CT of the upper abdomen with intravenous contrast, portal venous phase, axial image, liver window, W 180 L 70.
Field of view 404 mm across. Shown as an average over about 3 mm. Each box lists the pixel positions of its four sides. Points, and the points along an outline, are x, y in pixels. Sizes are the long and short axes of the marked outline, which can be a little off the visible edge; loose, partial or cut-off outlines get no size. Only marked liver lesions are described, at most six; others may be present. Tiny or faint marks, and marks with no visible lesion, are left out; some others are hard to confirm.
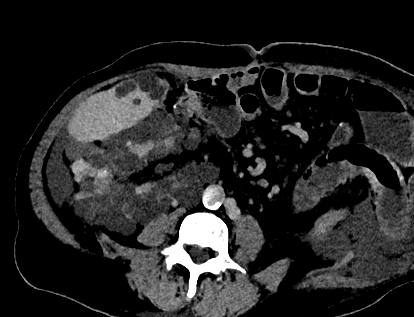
Description: This slice shows three marked areas that join into one lesion outside it. (1a) Oval hypoattenuating part, in the liver, at (151, 85). It is larger on the slices above. (1b) Oval hypoattenuating part, in the liver, at (127, 87). It is larger on the slices above. (1c) Hypoattenuating part in the liver, at (136, 101). It is larger on the slices above. Part 1a is hypoattenuating to the liver parenchyma by about 70 HU (15 versus 85 HU).